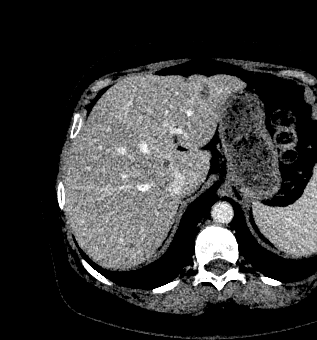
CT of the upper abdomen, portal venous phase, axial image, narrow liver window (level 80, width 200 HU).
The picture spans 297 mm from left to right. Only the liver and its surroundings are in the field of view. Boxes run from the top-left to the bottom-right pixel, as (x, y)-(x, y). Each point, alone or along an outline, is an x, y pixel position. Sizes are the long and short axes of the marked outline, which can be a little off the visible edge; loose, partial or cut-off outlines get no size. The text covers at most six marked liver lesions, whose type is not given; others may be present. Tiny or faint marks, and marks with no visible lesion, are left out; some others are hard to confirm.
Three focal liver lesions are marked on this slice. (1) 1.2 x 1.0 cm poorly enhancing, hypoattenuating lesion in the left hepatic lobe, within (200, 87)-(209, 98). (2) 0.7 cm hypoattenuating lesion in the liver, within (163, 160)-(169, 166). (3) Hypoattenuating lesion, 0.4 cm, in the right lobe, toward the back, within (130, 244)-(133, 247). Lesions 2 and 3 are too small to characterize. Lesion 1 measures about 55 HU against about 100 HU in the liver around it.